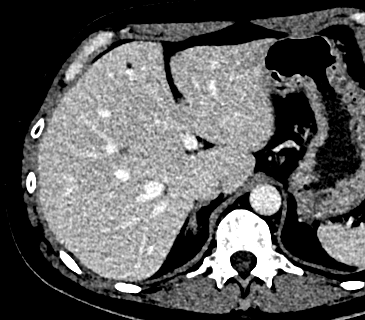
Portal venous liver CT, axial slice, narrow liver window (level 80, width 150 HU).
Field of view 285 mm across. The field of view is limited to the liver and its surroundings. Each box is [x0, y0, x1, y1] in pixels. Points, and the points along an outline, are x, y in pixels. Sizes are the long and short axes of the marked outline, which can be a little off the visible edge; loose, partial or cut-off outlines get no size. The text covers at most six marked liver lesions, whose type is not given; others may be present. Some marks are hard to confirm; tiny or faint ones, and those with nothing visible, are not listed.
FINDINGS: A hypoattenuating lesion is seen in the liver; it measures about 0.5 cm on this slice. It is too small to characterize. Location on the image: [126, 62, 131, 68].
Summary: Hypoattenuating lesion, 5 mm, in the liver.